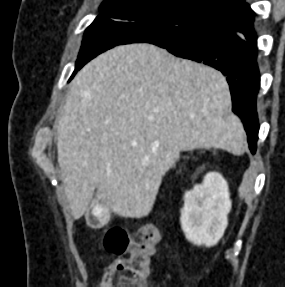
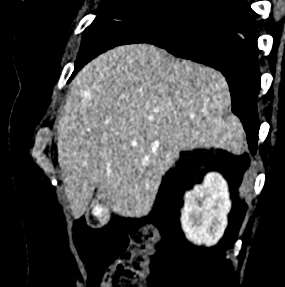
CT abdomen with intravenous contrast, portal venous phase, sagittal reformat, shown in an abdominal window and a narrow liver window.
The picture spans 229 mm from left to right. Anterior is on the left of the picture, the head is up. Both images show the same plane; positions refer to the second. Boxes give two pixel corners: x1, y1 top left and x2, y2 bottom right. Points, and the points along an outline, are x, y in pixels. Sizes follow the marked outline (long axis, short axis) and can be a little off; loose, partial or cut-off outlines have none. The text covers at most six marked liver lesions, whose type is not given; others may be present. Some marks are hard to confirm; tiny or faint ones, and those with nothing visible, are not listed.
- Findings: There is a hyperattenuating focal lesion in the right liver lobe, anteriorly, measuring about 10 x 7 mm.
- Appearance: It measures about 145 HU against about 100 HU in the liver around it.
- Position: 82,92 91,92 90,93 90,96 92,97 91,99 82,99 83,97 81,96.
- Impression: Hyperattenuating focal lesion, 1.0 cm, in the right liver lobe.